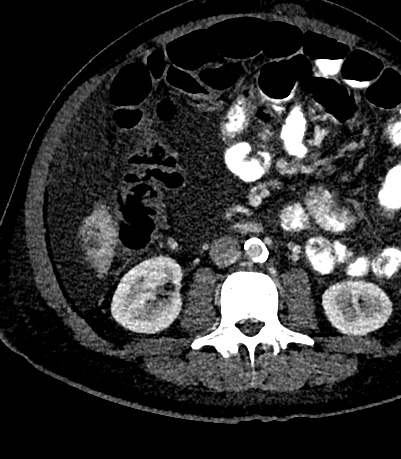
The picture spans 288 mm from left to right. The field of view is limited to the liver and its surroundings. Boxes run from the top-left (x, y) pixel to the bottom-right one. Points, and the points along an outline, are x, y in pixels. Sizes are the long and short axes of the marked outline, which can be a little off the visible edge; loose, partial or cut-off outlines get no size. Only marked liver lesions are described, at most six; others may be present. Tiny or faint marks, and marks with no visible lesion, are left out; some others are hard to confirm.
Portal venous CT of the liver, transverse slice, liver window.
On this image: This slice shows a hypoattenuating, poorly enhancing lesion in the right liver lobe. It is larger on the slices above. It measures about 55 HU against about 95 HU in the liver around it. Location on the image: (90, 240).
IMPRESSION: Hypoattenuating, poorly enhancing lesion in the right liver lobe.